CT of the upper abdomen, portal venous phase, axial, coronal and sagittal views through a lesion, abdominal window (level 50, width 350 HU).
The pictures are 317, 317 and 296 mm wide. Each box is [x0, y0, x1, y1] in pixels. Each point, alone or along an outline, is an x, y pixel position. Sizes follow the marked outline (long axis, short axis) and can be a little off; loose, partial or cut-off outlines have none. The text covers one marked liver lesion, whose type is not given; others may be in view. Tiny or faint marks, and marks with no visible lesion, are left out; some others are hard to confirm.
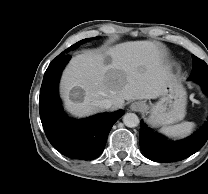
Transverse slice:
This slice shows a rounded hypoattenuating lesion mostly in the right hepatic lobe, about 2.7 x 2.6 cm. It is hypoattenuating to the liver parenchyma by about 55 HU (40 versus 95 HU). It is well circumscribed. Location on the image: [69, 86, 85, 102].
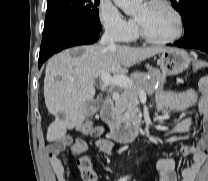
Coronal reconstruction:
2.6 x 1.9 cm. It lies within [69, 46, 85, 57].
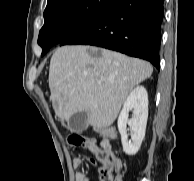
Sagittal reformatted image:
2.7 x 2.0 cm. Its bounding box is [86, 46, 102, 57].
Summary: The lesion has a longest axial diameter of 27 mm over all slices, spans 18 mm from top to bottom and holds about 6.7 mL.